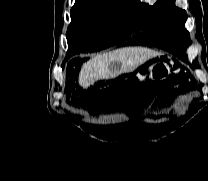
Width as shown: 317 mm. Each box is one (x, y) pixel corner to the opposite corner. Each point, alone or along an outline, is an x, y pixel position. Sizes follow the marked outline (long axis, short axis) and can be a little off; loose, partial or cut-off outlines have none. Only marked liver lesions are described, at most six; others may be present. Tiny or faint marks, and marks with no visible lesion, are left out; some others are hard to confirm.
CT of the upper abdomen, portal venous phase, coronal reformat, liver window, W 150 L 80.
FINDINGS: This plane shows a round hypoattenuating focal lesion in the left liver lobe, about 2.3 x 2.0 cm. Its attenuation is about 70 HU; the adjacent liver is about 100 HU. Outline: 113,60 118,60 118,61 121,63 121,67 120,68 120,70 118,72 118,73 116,74 111,73 111,72 108,69 108,66 109,64 111,62 112,62.
Conclusion: Round hypoattenuating focal lesion, 2.3 cm, in the left liver lobe.